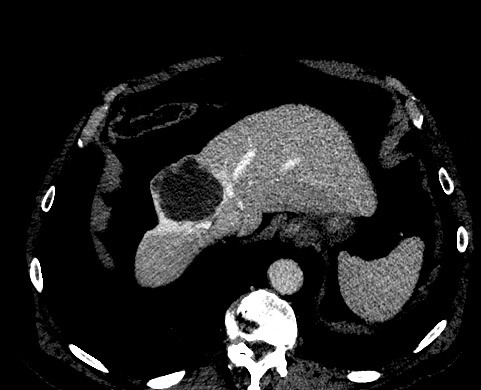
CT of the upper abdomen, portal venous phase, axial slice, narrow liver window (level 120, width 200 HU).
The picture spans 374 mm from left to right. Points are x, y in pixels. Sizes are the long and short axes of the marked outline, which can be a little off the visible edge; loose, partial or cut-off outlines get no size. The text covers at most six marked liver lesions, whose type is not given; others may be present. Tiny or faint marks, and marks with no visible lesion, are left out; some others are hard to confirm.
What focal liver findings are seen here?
A rounded poorly enhancing, hypoattenuating lesion is seen in the liver, subcapsular; it measures about 5.6 x 5.0 cm on this slice.
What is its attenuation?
It is hypoattenuating to the liver parenchyma by about 95 HU (40 versus 135 HU).